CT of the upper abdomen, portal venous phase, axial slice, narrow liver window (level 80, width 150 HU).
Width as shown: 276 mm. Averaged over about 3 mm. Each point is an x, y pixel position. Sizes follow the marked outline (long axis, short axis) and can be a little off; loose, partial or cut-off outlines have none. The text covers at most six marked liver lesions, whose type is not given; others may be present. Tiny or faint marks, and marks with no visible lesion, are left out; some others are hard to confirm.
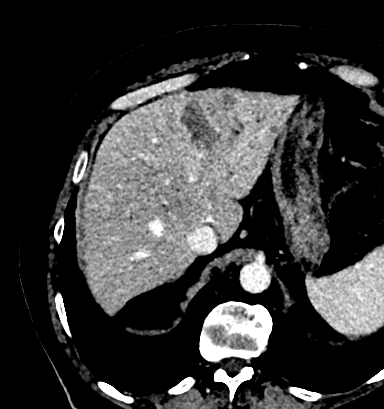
FINDINGS: This slice shows a lobulated hypoattenuating mass in the left liver lobe. It is larger on the slices below. It is hypoattenuating to the liver parenchyma by about 25 HU (75 versus 100 HU). It shows heterogeneous contrast enhancement, from about 45 to 100 HU. It could be a cluster of lesions or two adjacent lesions that have merged. Position: (195, 117).
IMPRESSION: Lobulated hypoattenuating mass in the left liver lobe on this slice.